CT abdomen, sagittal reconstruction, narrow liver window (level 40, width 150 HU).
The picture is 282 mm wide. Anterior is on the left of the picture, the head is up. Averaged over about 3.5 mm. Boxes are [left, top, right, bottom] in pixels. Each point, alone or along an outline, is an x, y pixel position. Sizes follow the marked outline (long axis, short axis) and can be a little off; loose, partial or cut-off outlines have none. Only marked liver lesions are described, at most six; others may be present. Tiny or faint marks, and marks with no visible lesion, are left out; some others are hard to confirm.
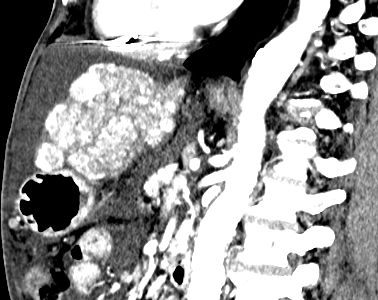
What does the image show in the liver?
There is a hyperattenuating mass lesion in the left hepatic lobe, measuring about 12.2 x 8.1 cm.
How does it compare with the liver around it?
It measures about 90 HU against about 20 HU in the liver around it. Its attenuation is heterogeneous.
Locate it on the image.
Position: [36, 63, 181, 185].